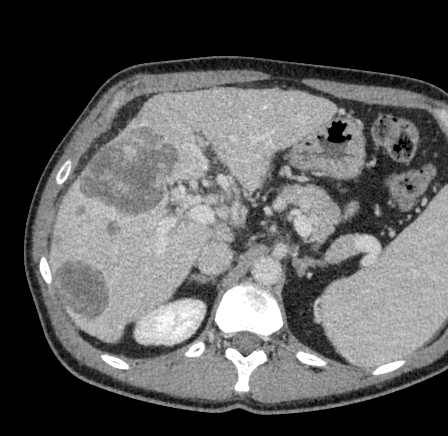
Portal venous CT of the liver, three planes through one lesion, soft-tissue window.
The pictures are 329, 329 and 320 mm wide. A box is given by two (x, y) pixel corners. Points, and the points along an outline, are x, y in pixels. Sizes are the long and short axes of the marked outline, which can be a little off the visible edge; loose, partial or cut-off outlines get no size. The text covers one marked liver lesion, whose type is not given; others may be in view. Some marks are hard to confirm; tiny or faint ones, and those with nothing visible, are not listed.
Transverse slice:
This slice shows an ovoid hypoattenuating mass in the right hepatic lobe, posteriorly, about 47 x 36 mm. Its attenuation is about 40 HU; the adjacent liver is about 110 HU. It is well defined. Position: (55, 261)-(107, 318).
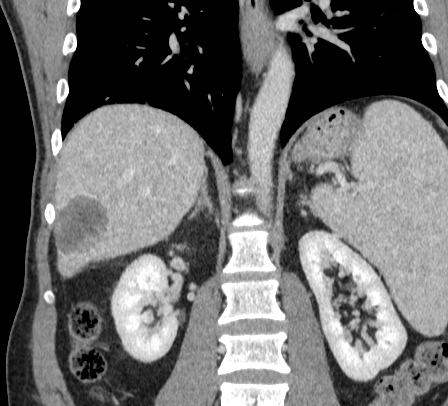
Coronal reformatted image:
45 x 37 mm. Its bounding box is (55, 196)-(106, 252).
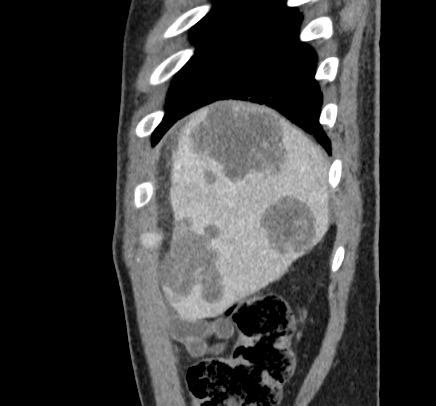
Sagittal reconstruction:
43 x 38 mm. Its bounding box is (262, 196)-(315, 254).
Conclusion: The lesion is 4.0 x 4.3 x 4.3 cm in extent (transverse x anteroposterior x craniocaudal), about 34 mL.